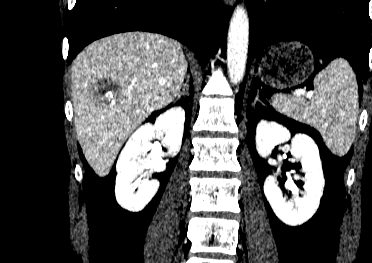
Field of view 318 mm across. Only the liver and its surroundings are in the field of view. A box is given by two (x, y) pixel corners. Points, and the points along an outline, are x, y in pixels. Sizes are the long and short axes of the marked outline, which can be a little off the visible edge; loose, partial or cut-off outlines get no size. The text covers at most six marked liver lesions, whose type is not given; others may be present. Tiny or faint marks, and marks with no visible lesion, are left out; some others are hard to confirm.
Portal venous abdominal CT, coronal reformat, liver window.
{"findings": "This plane shows a heterogeneously enhancing lesion in the right lobe, about 28 by 23 mm.", "appearance": "It ranges from about 70 to 185 HU.", "position": "(90, 77)-(121, 104).", "impression": "Heterogeneously enhancing lesion in the right lobe, up to 2.8 cm here."}